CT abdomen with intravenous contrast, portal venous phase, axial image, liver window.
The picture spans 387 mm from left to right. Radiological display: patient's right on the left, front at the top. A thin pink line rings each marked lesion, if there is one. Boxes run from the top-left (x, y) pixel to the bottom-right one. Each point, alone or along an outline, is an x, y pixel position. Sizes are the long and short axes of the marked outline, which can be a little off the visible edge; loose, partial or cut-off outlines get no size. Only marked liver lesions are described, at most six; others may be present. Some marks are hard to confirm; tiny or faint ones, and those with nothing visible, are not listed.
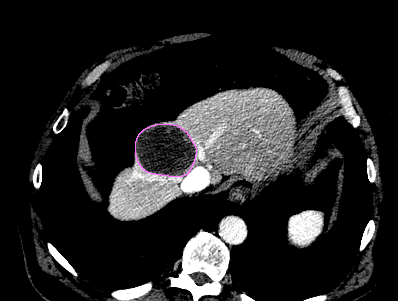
On this image: Hypoattenuating focal lesion in the liver, subcapsular, about 6.0 x 5.3 cm. It is hypoattenuating to the liver parenchyma by about 95 HU (20 versus 115 HU). It is well circumscribed.
Impression: Hypoattenuating focal lesion, 6.0 cm, in the liver.